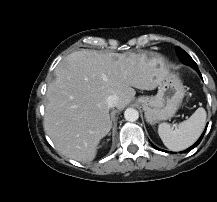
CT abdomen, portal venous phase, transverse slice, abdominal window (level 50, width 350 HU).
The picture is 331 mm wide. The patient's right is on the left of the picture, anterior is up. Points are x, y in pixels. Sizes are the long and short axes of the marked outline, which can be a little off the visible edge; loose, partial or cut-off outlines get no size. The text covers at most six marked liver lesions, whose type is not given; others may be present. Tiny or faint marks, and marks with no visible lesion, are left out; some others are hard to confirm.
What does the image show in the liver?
This slice shows at least six marked liver lesions. (1) Poorly enhancing, hypoattenuating lesion in the left lobe, at (149, 56). (2) Hypoattenuating focal lesion, in the right lobe, toward the front, at (65, 64). This slice passes near its upper end. (3) Hypoattenuating, poorly enhancing lesion in the left hepatic lobe, at (115, 58). This slice passes near its upper end. (4) 0.8 x 0.6 cm hypoattenuating focal lesion in the left liver lobe, at (158, 65). (5) Hypoattenuating lesion, 0.6 cm, in the left liver lobe, at (154, 77). (6) Hypoattenuating lesion in the right liver lobe, at (47, 100). Lesions 4 and 5 are too small to characterize.
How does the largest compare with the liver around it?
Lesion 1 measures about 45 HU against about 95 HU in the liver around it.